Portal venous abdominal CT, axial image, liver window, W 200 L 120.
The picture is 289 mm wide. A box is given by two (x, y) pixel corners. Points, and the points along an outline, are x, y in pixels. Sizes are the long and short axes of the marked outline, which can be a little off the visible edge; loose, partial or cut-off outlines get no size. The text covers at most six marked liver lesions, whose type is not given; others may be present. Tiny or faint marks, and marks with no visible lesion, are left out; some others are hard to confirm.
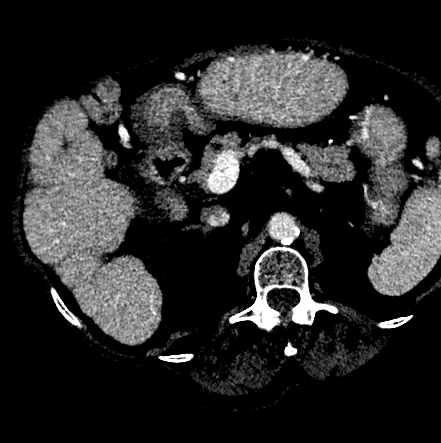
FINDINGS: There is a hypoattenuating lesion in the right liver lobe, measuring about 6 mm. At this size it is too small to characterize. It lies within (62, 141)-(69, 149).
IMPRESSION: Hypoattenuating lesion, 6 mm, in the right liver lobe.